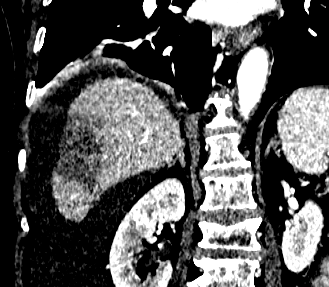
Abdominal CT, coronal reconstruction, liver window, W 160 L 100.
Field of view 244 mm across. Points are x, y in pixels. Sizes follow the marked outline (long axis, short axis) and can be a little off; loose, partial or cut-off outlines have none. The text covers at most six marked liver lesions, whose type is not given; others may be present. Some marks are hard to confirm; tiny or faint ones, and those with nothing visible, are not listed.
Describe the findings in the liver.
A hypoattenuating mass lesion is seen in the right liver lobe; it measures about 6.1 x 3.3 cm on this plane.
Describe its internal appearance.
It is hypoattenuating to the liver parenchyma by about 50 HU (65 versus 115 HU). It is heterogeneous, ranging from about 35 to 100 HU.